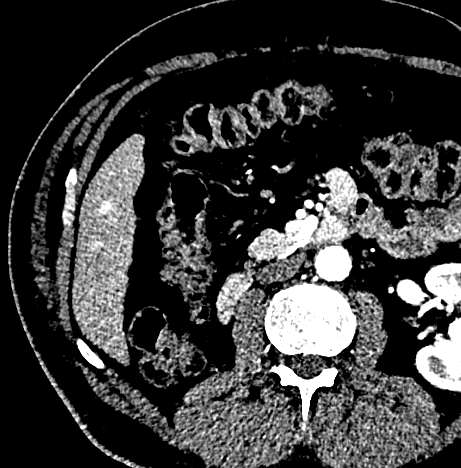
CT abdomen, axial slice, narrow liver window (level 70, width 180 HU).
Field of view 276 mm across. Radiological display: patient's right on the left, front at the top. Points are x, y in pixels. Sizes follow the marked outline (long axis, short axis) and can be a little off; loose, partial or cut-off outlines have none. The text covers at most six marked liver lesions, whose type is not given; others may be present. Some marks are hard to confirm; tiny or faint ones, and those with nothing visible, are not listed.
Hyperattenuating focal lesion in the right liver lobe. This slice passes near its upper end. It lies at (105, 207).